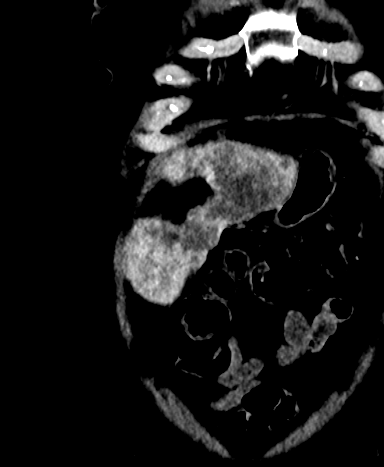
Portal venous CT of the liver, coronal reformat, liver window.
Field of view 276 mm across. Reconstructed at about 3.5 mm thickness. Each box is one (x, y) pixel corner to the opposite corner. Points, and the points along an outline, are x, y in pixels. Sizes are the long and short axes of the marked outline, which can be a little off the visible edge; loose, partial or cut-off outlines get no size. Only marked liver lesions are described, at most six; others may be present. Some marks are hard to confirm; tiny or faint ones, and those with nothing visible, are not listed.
- Findings: This plane shows a large hypoattenuating lesion in the left hepatic lobe.
- Appearance: Its attenuation is about 60 HU; the adjacent liver is about 85 HU. It enhances only in part, measuring from about 35 to 95 HU. Its outline is notched, as when neighboring lesions touch.
- Position: (239, 178).
- Impression: Large hypoattenuating lesion in the left hepatic lobe on this plane.